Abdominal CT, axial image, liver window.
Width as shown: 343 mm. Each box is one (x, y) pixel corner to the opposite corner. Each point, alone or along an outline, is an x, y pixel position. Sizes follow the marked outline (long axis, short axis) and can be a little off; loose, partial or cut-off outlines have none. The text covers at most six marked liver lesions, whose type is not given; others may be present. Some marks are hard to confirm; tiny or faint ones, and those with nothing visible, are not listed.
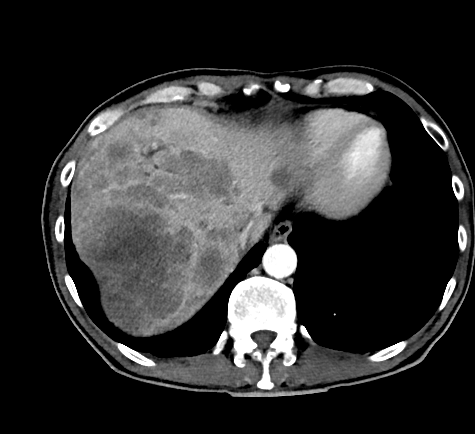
There are at least seven marked areas on this slice; they are parts of at least four liver lesions. (1a) Large hypoattenuating part mainly in the right lobe, at (142, 261). (1b) Hypoattenuating part, 3.2 x 2.4 cm, in the liver, within (192, 244) to (225, 287). (1c) Slightly hypoattenuating part, in the right hepatic lobe, at (120, 155). (2) Round hypoattenuating focal lesion, 1.7 x 1.6 cm, in the left liver lobe, within (270, 167) to (293, 188). (1d) Hypoattenuating part, in the liver, at (221, 234). (3) Ovoid hypoattenuating lesion, 1.0 x 0.7 cm, in the liver, within (150, 111) to (159, 124). Part 1a is hypoattenuating to the liver parenchyma by about 35 HU (50 versus 85 HU). It is heterogeneous, ranging from about 25 to 80 HU. It could be a cluster of lesions or two adjacent lesions that have merged.